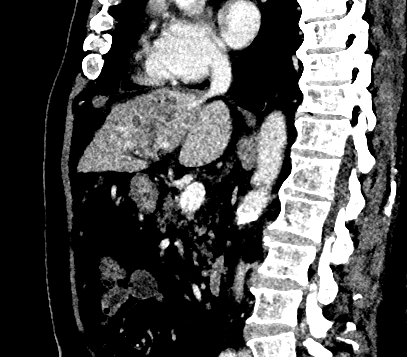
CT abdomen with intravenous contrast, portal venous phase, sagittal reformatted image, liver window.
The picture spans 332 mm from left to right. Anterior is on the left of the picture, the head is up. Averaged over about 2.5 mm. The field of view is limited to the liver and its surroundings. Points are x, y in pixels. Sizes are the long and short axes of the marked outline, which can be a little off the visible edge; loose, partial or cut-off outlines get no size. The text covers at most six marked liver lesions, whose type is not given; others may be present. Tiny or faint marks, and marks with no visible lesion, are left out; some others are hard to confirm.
Findings: This plane shows a faintly hypoattenuating mass lesion in the left liver lobe. It measures about 70 HU against about 85 HU in the liver around it. Location on the image: (151, 113).
Impression: Faintly hypoattenuating mass lesion in the left liver lobe on this plane.